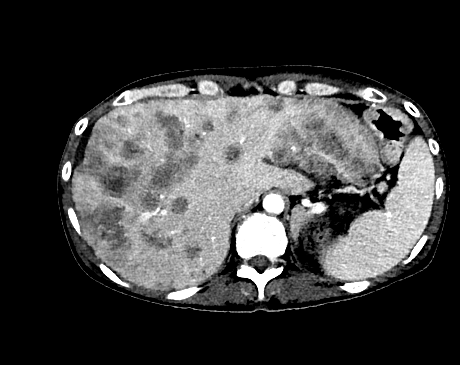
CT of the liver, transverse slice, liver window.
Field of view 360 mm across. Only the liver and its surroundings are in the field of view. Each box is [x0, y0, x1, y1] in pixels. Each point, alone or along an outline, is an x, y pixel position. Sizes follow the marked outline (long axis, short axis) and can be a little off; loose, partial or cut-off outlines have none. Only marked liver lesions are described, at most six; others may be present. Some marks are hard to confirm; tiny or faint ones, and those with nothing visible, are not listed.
- Findings: There are ten marked areas on this slice; they are parts of seven liver lesions. (1a) Large hypoattenuating part mainly in the right lobe, at (142, 177). (2) Large lobulated hypoattenuating mass lesion mainly in the left lobe, at (322, 147). (1b) Hypoattenuating part, in the right liver lobe, toward the back, at (107, 224). (1c) 27 by 14 mm oval hypoattenuating part in the right liver lobe, toward the back, within [140, 228, 172, 248]. (3) Round hypoattenuating lesion, 15 by 13 mm, in the right hepatic lobe, within [171, 197, 187, 213]. (4) 14 by 12 mm round hypoattenuating lesion in the liver, within [225, 146, 241, 161].
- Appearance: Part 1a's attenuation is about 85 HU; the adjacent liver is about 110 HU.
- Impression: Multiple liver lesions in both lobes. All are hypoattenuating to the liver.